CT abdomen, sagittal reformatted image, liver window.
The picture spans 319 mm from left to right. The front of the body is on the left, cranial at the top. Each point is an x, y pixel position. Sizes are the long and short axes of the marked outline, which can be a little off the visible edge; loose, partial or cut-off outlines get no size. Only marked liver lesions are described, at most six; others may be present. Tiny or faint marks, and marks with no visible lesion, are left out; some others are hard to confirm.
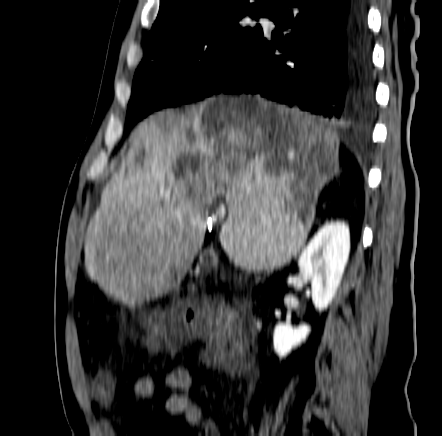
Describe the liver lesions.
There are four marked areas on this plane; they are parts of three liver lesions. (1a) Large hypoattenuating part, in the liver, at (239, 135). (2) Hypoattenuating lesion in the liver, at (173, 275). (3) Hypoattenuating lesion, 1.1 x 0.8 cm, in the liver, at (140, 156). (1b) Hypoattenuating part, 0.8 x 0.5 cm, in the liver, at (191, 137).
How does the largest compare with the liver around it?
Part 1a measures about 45 HU against about 80 HU in the liver around it. It may consist of adjoining lesions.